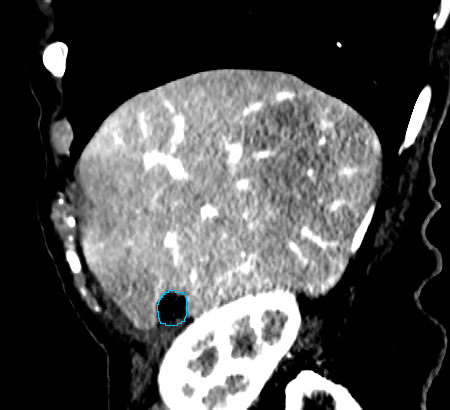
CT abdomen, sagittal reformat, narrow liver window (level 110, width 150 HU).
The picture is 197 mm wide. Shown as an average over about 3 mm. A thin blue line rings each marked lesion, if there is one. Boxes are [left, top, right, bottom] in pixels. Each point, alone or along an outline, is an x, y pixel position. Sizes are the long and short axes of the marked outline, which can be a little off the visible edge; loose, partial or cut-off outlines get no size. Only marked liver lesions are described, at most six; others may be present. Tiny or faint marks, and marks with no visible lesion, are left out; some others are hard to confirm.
Hypoattenuating focal lesion in the right hepatic lobe, about 16 x 13 mm. It is well circumscribed.